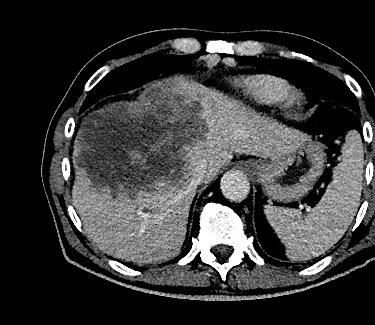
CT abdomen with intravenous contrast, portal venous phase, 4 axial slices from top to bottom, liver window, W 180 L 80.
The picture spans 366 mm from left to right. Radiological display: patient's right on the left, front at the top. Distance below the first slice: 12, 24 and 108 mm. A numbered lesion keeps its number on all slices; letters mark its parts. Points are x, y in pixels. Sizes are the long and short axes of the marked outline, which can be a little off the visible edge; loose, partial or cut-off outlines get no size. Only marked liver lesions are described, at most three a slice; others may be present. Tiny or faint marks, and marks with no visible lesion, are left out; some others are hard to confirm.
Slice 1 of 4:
(1) There is a hypoattenuating, poorly enhancing mass lesion mostly in the right hepatic lobe, measuring about 136 x 100 mm. It is hypoattenuating to the liver parenchyma by about 50 HU (40 versus 90 HU).
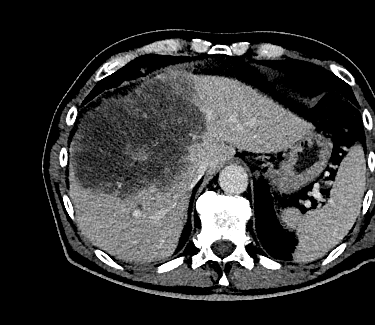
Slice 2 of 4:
(1) Hypoattenuating, poorly enhancing mass lesion mostly in the right hepatic lobe, about 151 x 106 mm. It is hypoattenuating to the liver parenchyma by about 55 HU (35 versus 90 HU).
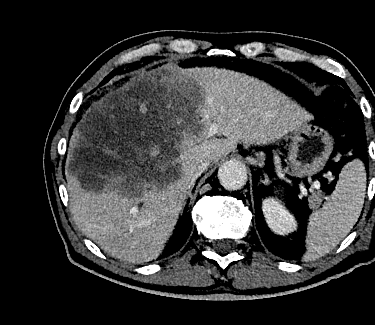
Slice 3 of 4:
(1) This slice shows a hypoattenuating, poorly enhancing lesion mostly in the right hepatic lobe, about 156 x 108 mm. Its attenuation is about 40 HU; the adjacent liver is about 90 HU.
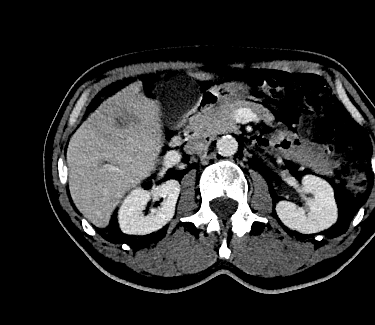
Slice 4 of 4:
(1) Ovoid hypoattenuating lesion in the right hepatic lobe, toward the front. It is larger on the slices above. Its attenuation is about 65 HU; the adjacent liver is about 85 HU. Location on the image: (124, 119).
Conclusion: One liver lesion is marked in the scan in the right lobe. It spans 138 mm transverse, 133 mm anteroposterior and 166 mm craniocaudal, volume about 1,100 mL.